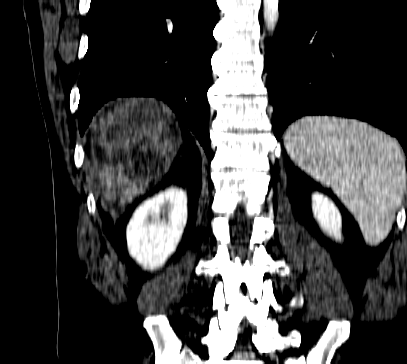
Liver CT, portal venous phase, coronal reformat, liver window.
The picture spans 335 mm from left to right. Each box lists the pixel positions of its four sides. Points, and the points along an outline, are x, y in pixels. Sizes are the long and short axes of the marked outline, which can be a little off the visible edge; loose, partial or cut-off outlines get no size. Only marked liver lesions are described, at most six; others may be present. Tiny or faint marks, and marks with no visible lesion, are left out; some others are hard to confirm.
- Findings: This plane shows two marked areas that join into one lesion outside it. (1a) Large part in the right hepatic lobe, at (118, 173). (1b) Part in the right lobe, at (171, 131).